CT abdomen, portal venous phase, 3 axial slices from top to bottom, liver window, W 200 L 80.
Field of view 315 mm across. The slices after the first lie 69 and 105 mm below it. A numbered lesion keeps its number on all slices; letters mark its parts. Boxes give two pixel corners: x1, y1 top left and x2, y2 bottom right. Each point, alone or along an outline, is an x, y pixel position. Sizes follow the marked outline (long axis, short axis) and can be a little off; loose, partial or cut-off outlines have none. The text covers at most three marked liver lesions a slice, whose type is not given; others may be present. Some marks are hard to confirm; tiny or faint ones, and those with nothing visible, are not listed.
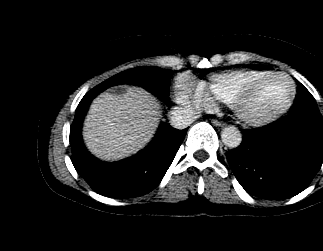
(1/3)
(1) A hypoattenuating, poorly enhancing focal lesion is seen in the right lobe, toward the front. Its attenuation is about 40 HU; the adjacent liver is about 100 HU. It lies at (121, 89).
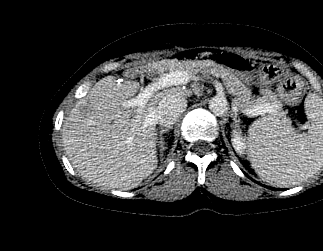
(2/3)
(2) There is a hypoattenuating lesion in the right lobe. Its attenuation is about 85 HU; the adjacent liver is about 105 HU. Location on the image: (86, 110).
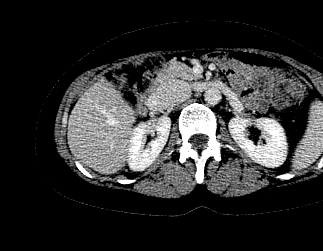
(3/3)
No focal liver lesion is marked on this slice.
Conclusion: The scan holds two marked liver lesions in the right lobe.